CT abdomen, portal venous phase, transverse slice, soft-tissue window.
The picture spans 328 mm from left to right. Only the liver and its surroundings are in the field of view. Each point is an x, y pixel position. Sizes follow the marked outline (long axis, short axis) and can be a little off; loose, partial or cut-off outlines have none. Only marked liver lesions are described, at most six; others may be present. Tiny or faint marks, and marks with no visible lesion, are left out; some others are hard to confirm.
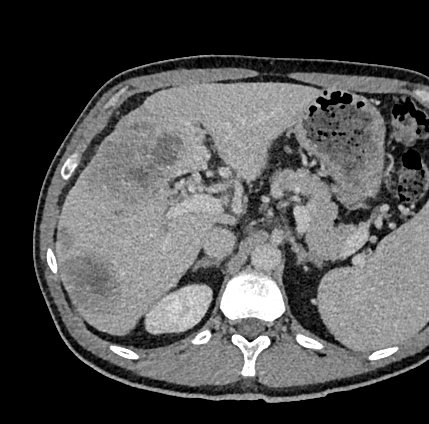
Three marked liver lesions are seen on this slice. (1) Poorly enhancing, hypoattenuating lesion, 8.0 x 6.2 cm, mostly in the right hepatic lobe, at (131, 164). (2) 5.2 x 4.1 cm hypoattenuating, poorly enhancing lesion in the right lobe, toward the back, at (93, 282). (3) Ovoid poorly enhancing, hypoattenuating lesion, 1.7 x 1.1 cm, in the right hepatic lobe, abutting the liver capsule, at (66, 240). Lesion 1 is hypoattenuating to the liver parenchyma by about 30 HU (60 versus 90 HU).